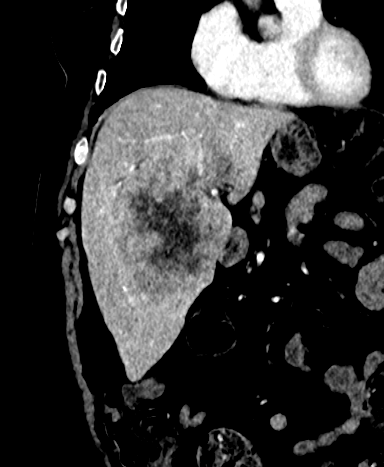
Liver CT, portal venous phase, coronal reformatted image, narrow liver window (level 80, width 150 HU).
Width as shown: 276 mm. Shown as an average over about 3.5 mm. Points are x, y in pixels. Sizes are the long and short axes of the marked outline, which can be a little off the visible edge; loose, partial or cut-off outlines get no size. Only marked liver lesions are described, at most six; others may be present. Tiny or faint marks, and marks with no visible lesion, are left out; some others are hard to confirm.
{"findings": "This plane shows two marked areas that join into one lesion outside it. (1a) Large lobulated hypoattenuating part, in the liver, at (167, 239). (1b) Hypoattenuating part in the left lobe, at (224, 169).", "appearance": "Part 1a's attenuation is about 65 HU; the adjacent liver is about 100 HU. It is partially enhancing, ranging from about 25 to 95 HU. It may consist of adjoining lesions."}